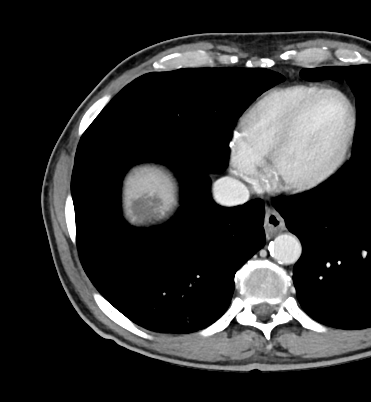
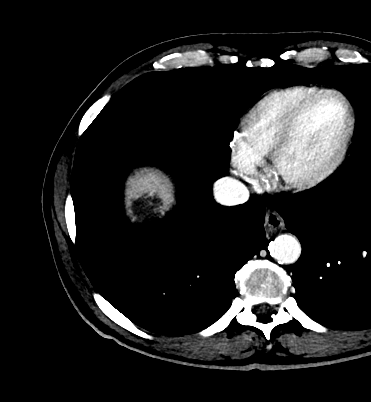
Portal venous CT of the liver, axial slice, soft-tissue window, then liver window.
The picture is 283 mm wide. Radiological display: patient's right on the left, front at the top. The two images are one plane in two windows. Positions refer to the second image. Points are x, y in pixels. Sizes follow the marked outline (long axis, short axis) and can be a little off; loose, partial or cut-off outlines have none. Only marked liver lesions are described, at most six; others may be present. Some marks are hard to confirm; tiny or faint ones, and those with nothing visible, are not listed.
FINDINGS: Rounded poorly enhancing, hypoattenuating focal lesion in the right liver lobe, about 2.3 x 1.9 cm. Its attenuation is about 40 HU; the adjacent liver is about 110 HU.
IMPRESSION: Rounded poorly enhancing, hypoattenuating focal lesion, 2.3 cm, in the right liver lobe.